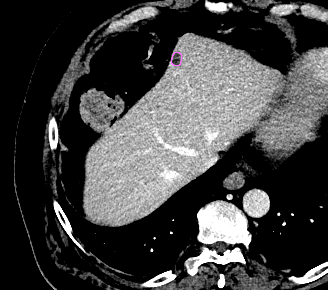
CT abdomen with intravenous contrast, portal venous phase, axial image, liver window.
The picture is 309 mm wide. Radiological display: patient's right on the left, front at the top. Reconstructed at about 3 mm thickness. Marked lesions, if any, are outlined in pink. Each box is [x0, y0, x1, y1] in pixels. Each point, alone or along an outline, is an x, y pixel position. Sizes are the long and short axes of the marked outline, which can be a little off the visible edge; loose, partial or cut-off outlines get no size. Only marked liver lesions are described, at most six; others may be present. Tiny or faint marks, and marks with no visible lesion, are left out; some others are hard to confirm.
Ovoid hypoattenuating lesion in the left lobe, about 12 by 8 mm. It measures about 20 HU against about 85 HU in the liver around it. It is well defined.